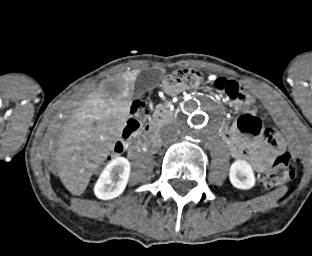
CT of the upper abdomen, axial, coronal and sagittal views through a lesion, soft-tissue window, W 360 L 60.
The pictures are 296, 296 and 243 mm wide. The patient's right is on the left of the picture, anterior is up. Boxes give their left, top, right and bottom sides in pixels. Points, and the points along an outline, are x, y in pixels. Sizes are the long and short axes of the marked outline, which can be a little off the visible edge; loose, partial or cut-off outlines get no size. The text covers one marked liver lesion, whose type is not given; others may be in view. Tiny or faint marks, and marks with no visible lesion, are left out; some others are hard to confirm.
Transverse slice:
There is a hypoattenuating focal lesion mostly in the right hepatic lobe, measuring about 2.6 x 2.2 cm. Its attenuation is about 60 HU; the adjacent liver is about 85 HU. It lies within left=101, top=75, right=125, bottom=99.
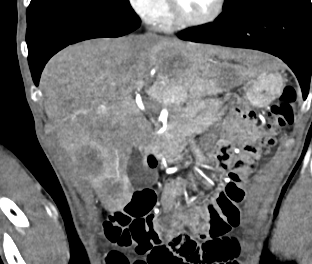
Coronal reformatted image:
2.4 x 2.2 cm. Location on the image: left=101, top=178, right=124, bottom=200.
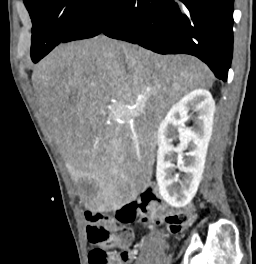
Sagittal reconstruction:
2.5 x 2.2 cm. Its bounding box is left=76, top=177, right=99, bottom=202.
IMPRESSION: The lesion is 2.5 x 2.4 x 2.5 cm in extent (transverse x anteroposterior x craniocaudal), about 6.4 mL.